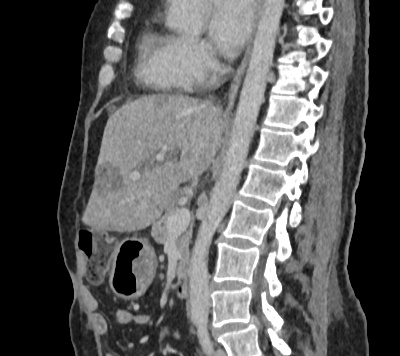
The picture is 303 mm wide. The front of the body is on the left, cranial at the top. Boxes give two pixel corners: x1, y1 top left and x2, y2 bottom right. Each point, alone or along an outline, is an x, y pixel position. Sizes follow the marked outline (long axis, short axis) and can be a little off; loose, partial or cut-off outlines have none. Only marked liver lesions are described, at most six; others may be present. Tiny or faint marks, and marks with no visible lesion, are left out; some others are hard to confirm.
CT of the liver, portal venous phase, sagittal reformat, soft-tissue window, W 400 L 50.
{"findings": "A hypoattenuating, poorly enhancing lesion is seen in the left lobe, abutting the liver capsule; it measures about 2.5 x 2.1 cm on this plane.", "appearance": "Its attenuation is about 45 HU; the adjacent liver is about 85 HU.", "position": "Its outline runs through 104,162 109,162 110,164 117,166 122,174 123,186 116,192 101,194 98,193 95,189 97,181 97,169 98,166 103,164.", "impression": "Hypoattenuating, poorly enhancing lesion in the left lobe, up to 2.5 cm here."}